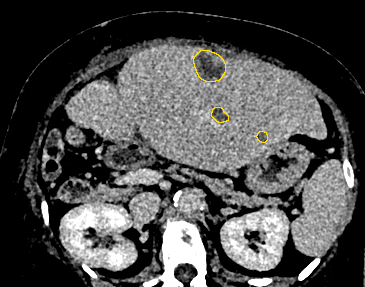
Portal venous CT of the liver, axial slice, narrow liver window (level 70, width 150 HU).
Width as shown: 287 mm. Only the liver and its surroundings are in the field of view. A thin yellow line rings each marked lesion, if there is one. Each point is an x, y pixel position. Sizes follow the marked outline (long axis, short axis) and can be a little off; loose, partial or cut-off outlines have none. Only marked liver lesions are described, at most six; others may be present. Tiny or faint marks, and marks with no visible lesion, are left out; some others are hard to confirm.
FINDINGS: Three focal liver lesions are marked on this slice. (1) 26 x 22 mm round hypoattenuating, poorly enhancing lesion in the liver, at (210, 67). (2) Ovoid hypoattenuating, poorly enhancing lesion, 13 x 9 mm, in the liver, at (218, 114). (3) 8 mm hypoattenuating focal lesion in the liver, at (262, 136). Lesion 3 is too small to characterize. Lesion 1 is hypoattenuating to the liver parenchyma by about 40 HU (40 versus 80 HU).
Summary: Three liver lesions, the largest 2.6 cm on this slice. All are hypoattenuating to the liver.